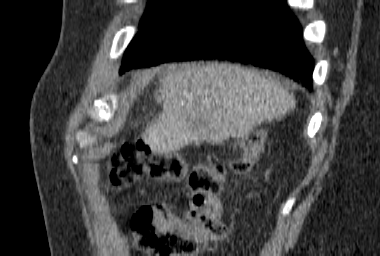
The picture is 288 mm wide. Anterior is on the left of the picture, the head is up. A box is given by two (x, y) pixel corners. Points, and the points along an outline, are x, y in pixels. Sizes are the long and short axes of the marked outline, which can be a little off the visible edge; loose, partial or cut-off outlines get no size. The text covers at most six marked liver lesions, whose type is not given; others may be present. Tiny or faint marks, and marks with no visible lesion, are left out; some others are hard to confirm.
CT of the upper abdomen, portal venous phase, sagittal reformat, soft-tissue window.
{"findings": "Hypoattenuating lesion in the right liver lobe.", "appearance": "It is hypoattenuating to the liver parenchyma by about 25 HU (50 versus 75 HU).", "position": "(196, 117).", "impression": "Hypoattenuating lesion in the right liver lobe on this plane."}